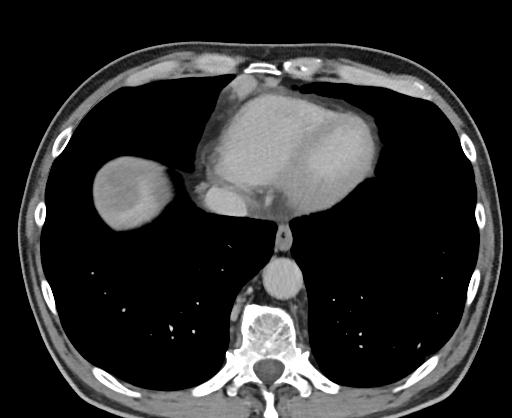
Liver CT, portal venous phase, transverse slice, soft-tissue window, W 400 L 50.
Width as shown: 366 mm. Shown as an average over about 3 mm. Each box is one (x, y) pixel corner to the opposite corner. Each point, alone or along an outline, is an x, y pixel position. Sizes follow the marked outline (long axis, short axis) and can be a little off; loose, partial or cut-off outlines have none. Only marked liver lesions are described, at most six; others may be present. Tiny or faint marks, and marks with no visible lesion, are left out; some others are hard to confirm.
FINDINGS: A hypoattenuating lesion is seen mainly in the right lobe. This slice passes near its upper end. Position: (122, 186).
IMPRESSION: Hypoattenuating lesion mainly in the right lobe.